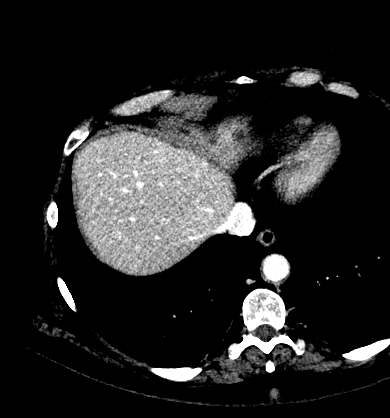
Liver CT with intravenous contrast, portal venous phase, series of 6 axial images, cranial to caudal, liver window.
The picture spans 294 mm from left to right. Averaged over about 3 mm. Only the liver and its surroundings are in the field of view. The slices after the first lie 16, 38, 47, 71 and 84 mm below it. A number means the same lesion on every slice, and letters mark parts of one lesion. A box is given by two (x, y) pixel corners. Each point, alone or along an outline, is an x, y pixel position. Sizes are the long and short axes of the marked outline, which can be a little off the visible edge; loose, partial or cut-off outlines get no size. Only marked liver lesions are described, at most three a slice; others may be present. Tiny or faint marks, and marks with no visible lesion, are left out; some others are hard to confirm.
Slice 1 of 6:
(1) There is a hypoattenuating focal lesion in the left liver lobe, measuring about 0.6 cm. Location on the image: (234, 132)-(241, 139).
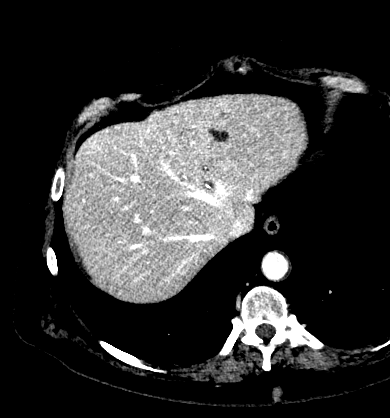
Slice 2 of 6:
(2) An ovoid hypoattenuating focal lesion is seen in the left hepatic lobe; it measures about 1.3 x 0.7 cm on this slice. It is hypoattenuating to the liver parenchyma by about 95 HU (20 versus 115 HU). It is well defined. Position: (211, 131)-(227, 140).
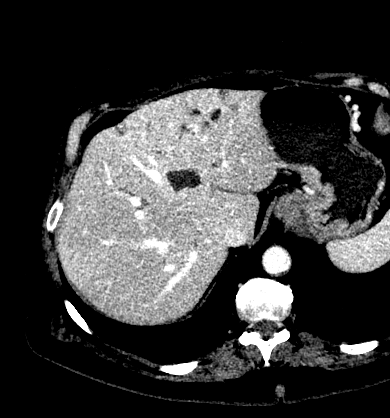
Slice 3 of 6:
Four marked liver lesions are seen on this slice. (3) Hypoattenuating lesion, 2.4 x 1.5 cm, in the liver, within (169, 170)-(199, 189). (4) 1.0 x 0.7 cm ovoid hypoattenuating lesion in the left liver lobe, within (210, 109)-(220, 120). (5) Hypoattenuating lesion, 0.5 cm, in the liver, within (193, 109)-(198, 114). Lesion 5 is too small to characterize. Lesion 3 measures about 25 HU against about 120 HU in the liver around it. Its margin is well defined.
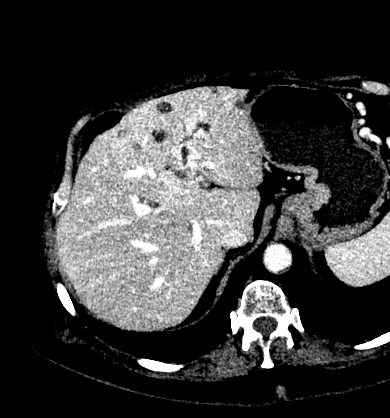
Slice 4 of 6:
Three focal liver lesions are marked on this slice. (6) Rounded hypoattenuating lesion, 1.2 x 1.0 cm, in the liver, within (156, 101)-(171, 113). (7) Round hypoattenuating focal lesion, 1.1 x 1.0 cm, in the liver, within (153, 130)-(165, 141). (8) Hypoattenuating focal lesion, in the liver, at (206, 126). Lesion 6 measures about 40 HU against about 120 HU in the liver around it. It is well defined.
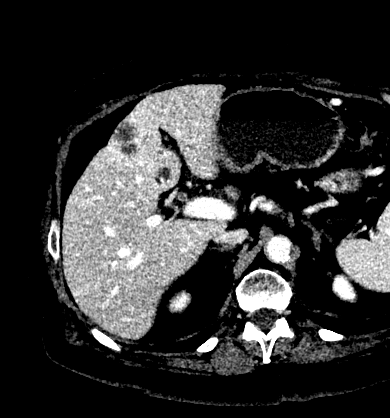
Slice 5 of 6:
Two marked liver lesions are seen on this slice. (9) Hypoattenuating, poorly enhancing focal lesion, 2.4 x 1.6 cm, in the right hepatic lobe, toward the front, within (115, 124)-(136, 155). (10) Ovoid hypoattenuating lesion, 1.3 x 1.0 cm, in the right liver lobe, within (156, 167)-(170, 182). Lesion 9's attenuation is about 55 HU; the adjacent liver is about 125 HU.
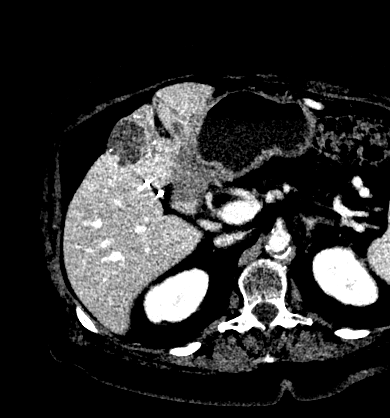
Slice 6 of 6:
(9) There is a poorly enhancing, hypoattenuating mass lesion in the right lobe, anteriorly, subcapsular, measuring about 3.6 x 2.9 cm. Its attenuation is about 50 HU; the adjacent liver is about 120 HU. Its margin is well defined. Position: (109, 119)-(147, 165).
Summary: More than 15 liver lesions are marked in the scan in both lobes. The largest is 3.1 x 3.6 x 3.2 cm in extent (transverse x anteroposterior x craniocaudal), about 16 mL.